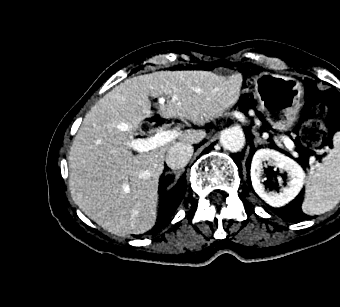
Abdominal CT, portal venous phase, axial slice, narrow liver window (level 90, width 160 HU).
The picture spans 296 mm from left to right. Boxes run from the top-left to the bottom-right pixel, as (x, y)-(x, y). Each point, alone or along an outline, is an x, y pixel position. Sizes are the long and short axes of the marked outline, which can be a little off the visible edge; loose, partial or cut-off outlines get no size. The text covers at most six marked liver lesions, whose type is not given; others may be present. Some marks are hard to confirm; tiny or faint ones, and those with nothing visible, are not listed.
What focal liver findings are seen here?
Poorly enhancing, hypoattenuating lesion in the left lobe, subcapsular.
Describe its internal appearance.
Its attenuation is about 45 HU; the adjacent liver is about 120 HU. Its margin is well defined.
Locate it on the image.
Position: (224, 72).